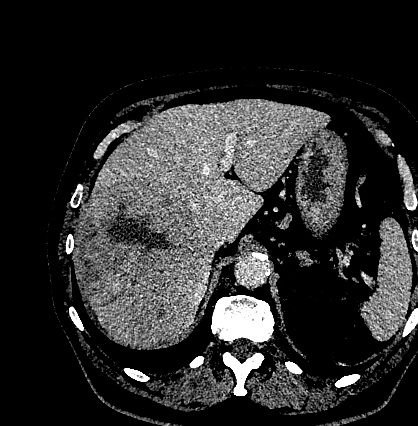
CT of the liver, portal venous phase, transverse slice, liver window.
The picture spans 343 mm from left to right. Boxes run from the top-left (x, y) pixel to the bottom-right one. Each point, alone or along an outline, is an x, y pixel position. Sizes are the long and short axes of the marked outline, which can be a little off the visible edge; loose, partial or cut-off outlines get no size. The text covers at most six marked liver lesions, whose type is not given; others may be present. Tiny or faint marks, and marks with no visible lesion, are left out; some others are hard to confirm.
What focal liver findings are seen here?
Large mildly hypoattenuating lesion mainly in the right lobe.
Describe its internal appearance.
It measures about 70 HU against about 80 HU in the liver around it.
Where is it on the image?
Location on the image: (144, 262).